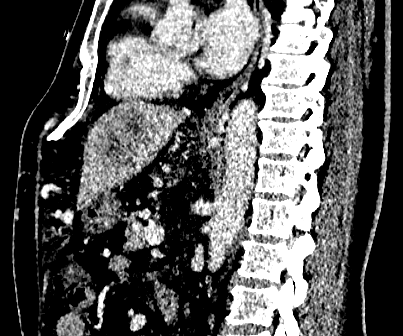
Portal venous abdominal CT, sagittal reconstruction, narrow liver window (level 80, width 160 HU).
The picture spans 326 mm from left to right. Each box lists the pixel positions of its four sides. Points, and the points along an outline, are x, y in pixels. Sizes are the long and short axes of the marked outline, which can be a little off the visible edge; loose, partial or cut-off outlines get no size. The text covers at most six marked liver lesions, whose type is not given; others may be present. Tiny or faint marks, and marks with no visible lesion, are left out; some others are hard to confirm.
Findings: There is a hypoattenuating lesion in the left lobe, measuring about 57 x 46 mm. It measures about 80 HU against about 100 HU in the liver around it. It shows heterogeneous contrast enhancement, from about 40 to 110 HU. Location on the image: left=88, top=105, right=151, bottom=173.
Impression: Hypoattenuating lesion in the left lobe, 5.7 cm on this plane.